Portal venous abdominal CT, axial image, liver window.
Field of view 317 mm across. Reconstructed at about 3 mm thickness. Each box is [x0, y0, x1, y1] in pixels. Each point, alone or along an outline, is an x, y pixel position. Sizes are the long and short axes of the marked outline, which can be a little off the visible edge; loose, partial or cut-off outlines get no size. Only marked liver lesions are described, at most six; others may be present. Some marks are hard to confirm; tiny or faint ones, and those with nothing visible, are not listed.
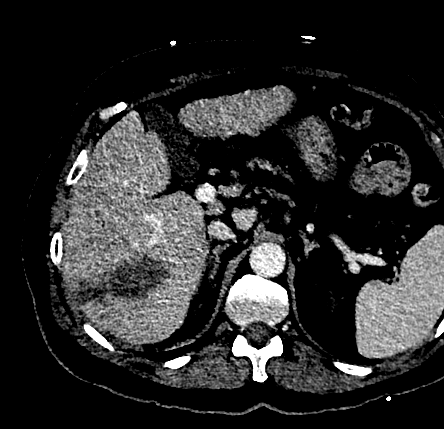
FINDINGS: There is a lobulated hypoattenuating, poorly enhancing lesion in the right liver lobe, measuring about 72 by 30 mm overall. It is hypoattenuating to the liver parenchyma by about 50 HU (35 versus 85 HU). Its outline is notched, as when neighboring lesions touch. Outline: 142,255 147,255 160,261 166,266 168,270 168,276 162,283 145,297 132,300 109,296 103,301 93,299 83,304 79,304 73,301 72,295 81,284 97,288 104,280 106,274 116,266 134,257.
IMPRESSION: Lobulated hypoattenuating, poorly enhancing lesion in the right liver lobe, 7.2 cm on this slice.